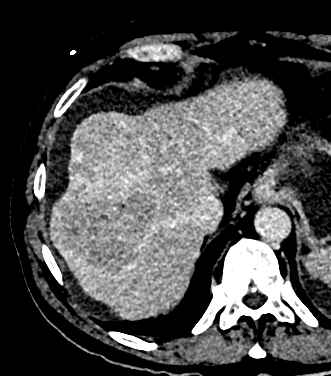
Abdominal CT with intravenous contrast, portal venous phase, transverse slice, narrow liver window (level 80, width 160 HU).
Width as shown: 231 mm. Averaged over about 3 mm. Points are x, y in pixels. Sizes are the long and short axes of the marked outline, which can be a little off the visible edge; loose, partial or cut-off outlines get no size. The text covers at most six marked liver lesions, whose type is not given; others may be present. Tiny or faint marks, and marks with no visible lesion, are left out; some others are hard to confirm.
Findings: There is a faintly hypoattenuating lesion in the right hepatic lobe, measuring about 71 x 54 mm. It is hypoattenuating to the liver parenchyma by about 15 HU (90 versus 105 HU).
Summary: Faintly hypoattenuating lesion in the right hepatic lobe, up to 7.1 cm here.